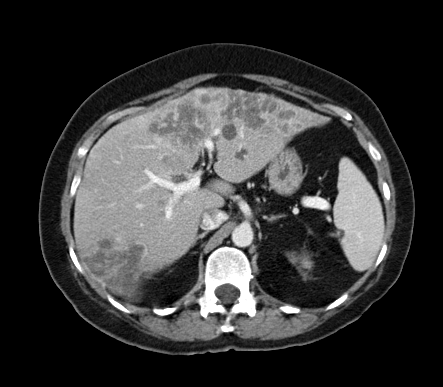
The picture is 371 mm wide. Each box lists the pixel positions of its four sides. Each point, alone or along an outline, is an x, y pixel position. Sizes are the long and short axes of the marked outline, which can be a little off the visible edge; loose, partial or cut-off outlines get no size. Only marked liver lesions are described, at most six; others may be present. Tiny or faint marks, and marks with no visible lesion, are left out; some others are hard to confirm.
Liver CT, axial slice, soft-tissue window, W 400 L 50.
FINDINGS: Four focal liver lesions are marked on this slice. (1) Hypoattenuating mass, 123 x 44 mm overall, mainly in the left lobe, subcapsular, within left=149, top=89, right=294, bottom=148. (2) Hypoattenuating lesion, 57 x 52 mm, in the right liver lobe, toward the back, abutting the liver capsule, within left=83, top=239, right=142, bottom=299. (3) Hypoattenuating focal lesion in the liver, at (179, 164). (4) 10 x 7 mm ovoid hypoattenuating lesion in the left liver lobe, within left=236, top=149, right=246, bottom=158. Lesion 1 measures about 60 HU against about 110 HU in the liver around it. It is heterogeneous, ranging from about 25 to 115 HU. It could be a cluster of lesions or two adjacent lesions that have merged.
Conclusion: Multiple liver lesions in both lobes, up to 12.3 cm here. All are hypoattenuating to the liver.